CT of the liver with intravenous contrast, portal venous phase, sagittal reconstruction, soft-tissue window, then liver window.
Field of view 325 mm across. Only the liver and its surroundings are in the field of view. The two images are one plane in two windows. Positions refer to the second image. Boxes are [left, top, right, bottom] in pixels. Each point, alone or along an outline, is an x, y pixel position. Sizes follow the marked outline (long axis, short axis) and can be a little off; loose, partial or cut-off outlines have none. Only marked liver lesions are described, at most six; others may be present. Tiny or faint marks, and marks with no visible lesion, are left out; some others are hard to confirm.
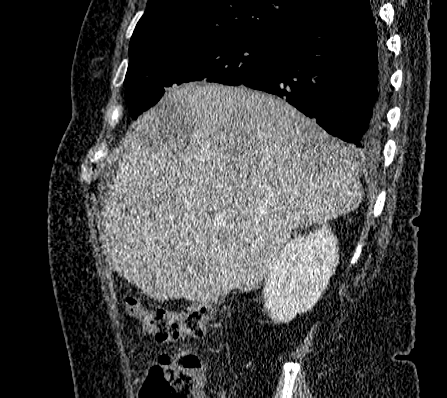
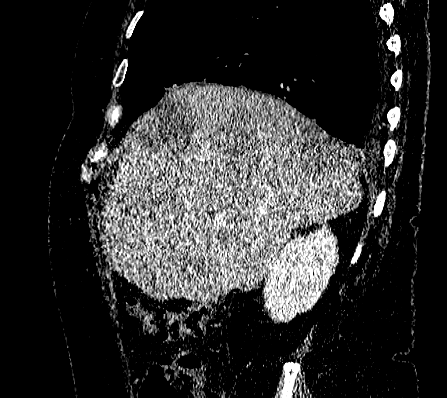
On this image: At least four marked liver lesions are seen on this plane. (1) 45 by 38 mm round hypoattenuating, poorly enhancing lesion in the liver, abutting the liver capsule, within [134, 98, 193, 156]. (2) Mildly hypoattenuating mass lesion in the right lobe, at (235, 141). (3) Hypoattenuating mass lesion, in the right liver lobe, toward the back, subcapsular, at (314, 145). (4) Poorly enhancing, hypoattenuating focal lesion, in the right lobe, at (200, 266). This plane passes near its edge. Lesion 1 measures about 55 HU against about 85 HU in the liver around it.
Conclusion: Multiple liver lesions. All are hypoattenuating to the liver.